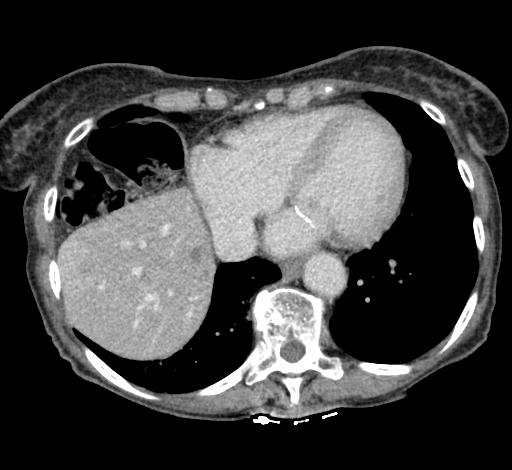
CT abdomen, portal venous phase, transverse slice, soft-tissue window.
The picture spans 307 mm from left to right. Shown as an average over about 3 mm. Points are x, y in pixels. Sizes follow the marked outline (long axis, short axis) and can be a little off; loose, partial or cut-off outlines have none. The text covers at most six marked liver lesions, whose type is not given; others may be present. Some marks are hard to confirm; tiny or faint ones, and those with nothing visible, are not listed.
{"findings": "At least two marked liver lesions are seen on this slice. (1) Hypoattenuating focal lesion in the right liver lobe, at (195, 257). (2) Hypoattenuating focal lesion in the right lobe, at (86, 269). It is larger on the slices below.", "appearance": "Lesion 1's attenuation is about 80 HU; the adjacent liver is about 105 HU.", "impression": "Multiple liver lesions in the right lobe."}